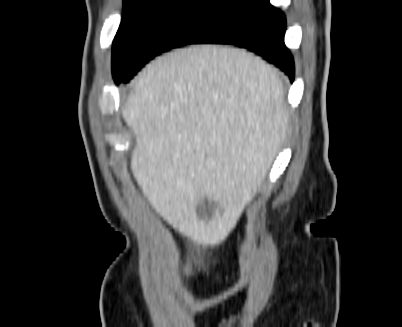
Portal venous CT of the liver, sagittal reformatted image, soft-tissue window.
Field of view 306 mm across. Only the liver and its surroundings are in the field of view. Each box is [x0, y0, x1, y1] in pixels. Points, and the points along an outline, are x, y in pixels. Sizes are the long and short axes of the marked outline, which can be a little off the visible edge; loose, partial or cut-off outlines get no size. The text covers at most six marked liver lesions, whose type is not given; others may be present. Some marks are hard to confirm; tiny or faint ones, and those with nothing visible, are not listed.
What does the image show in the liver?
This plane shows a hypoattenuating, poorly enhancing focal lesion in the right hepatic lobe, about 20 x 18 mm.
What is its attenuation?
It is hypoattenuating to the liver parenchyma by about 75 HU (45 versus 120 HU).
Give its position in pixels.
Outline: 201,197 212,197 213,201 217,201 219,212 217,213 217,216 212,217 212,220 199,220 199,217 197,216 196,205 198,204 198,201 201,200.